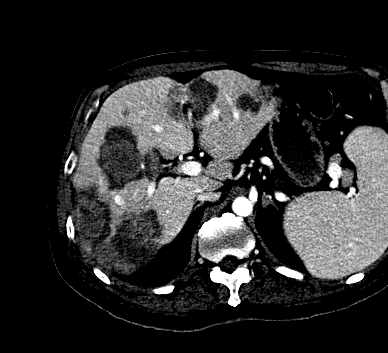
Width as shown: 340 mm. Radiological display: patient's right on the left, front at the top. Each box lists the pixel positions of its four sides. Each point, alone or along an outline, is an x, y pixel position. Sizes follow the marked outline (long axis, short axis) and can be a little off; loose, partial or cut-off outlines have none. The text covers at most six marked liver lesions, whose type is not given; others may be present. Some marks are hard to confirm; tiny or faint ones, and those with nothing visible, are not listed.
CT of the upper abdomen, transverse slice, narrow liver window (level 110, width 160 HU).
Findings: There are five marked areas on this slice; they are parts of two liver lesions. (1a) Large hypoattenuating part, in the right liver lobe, at (129, 236). (1b) 5.7 x 4.4 cm hypoattenuating part in the right lobe, within left=98, top=126, right=146, bottom=189. (1c) Hypoattenuating part, mostly in the left hepatic lobe, at (199, 95). (1d) 3.1 x 1.9 cm oval hypoattenuating part in the left hepatic lobe, within left=236, top=90, right=269, bottom=113. (2) Hypoattenuating lesion, in the right liver lobe, at (125, 112). Part 1a measures about 60 HU against about 120 HU in the liver around it. Its outline is notched, as when neighboring lesions touch.
IMPRESSION: Multiple liver lesions in both lobes. All are hypoattenuating to the liver.